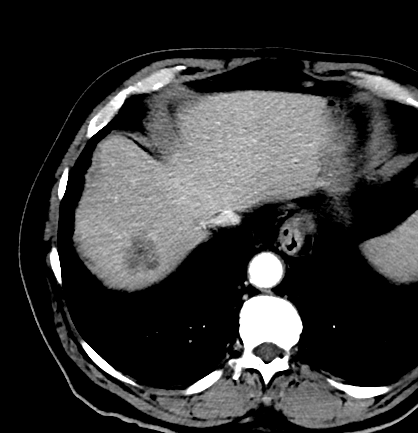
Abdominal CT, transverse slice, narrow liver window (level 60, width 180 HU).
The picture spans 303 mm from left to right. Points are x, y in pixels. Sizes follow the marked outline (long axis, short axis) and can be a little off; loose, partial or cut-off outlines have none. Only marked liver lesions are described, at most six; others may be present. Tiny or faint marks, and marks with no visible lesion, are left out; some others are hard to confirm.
This slice shows a round hypoattenuating lesion in the right liver lobe, about 29 x 27 mm. It is hypoattenuating to the liver parenchyma by about 30 HU (50 versus 80 HU).